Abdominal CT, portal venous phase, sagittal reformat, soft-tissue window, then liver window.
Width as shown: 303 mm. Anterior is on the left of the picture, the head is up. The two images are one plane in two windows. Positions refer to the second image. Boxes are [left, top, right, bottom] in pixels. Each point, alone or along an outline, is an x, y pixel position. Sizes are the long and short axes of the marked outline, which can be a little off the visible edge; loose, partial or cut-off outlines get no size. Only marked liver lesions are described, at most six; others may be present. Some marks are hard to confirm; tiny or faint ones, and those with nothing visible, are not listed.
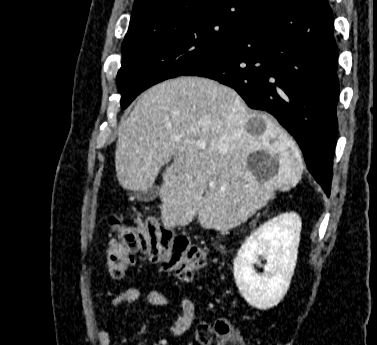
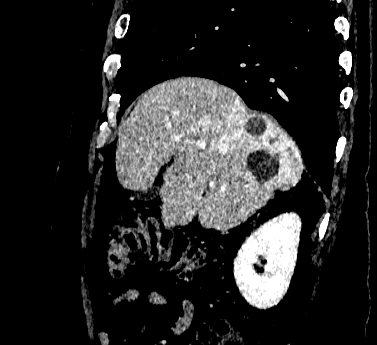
- Findings: Two marked liver lesions are seen on this plane. (1) Rounded hypoattenuating focal lesion, 27 by 26 mm, in the right lobe, toward the back, outline 259,149 263,149 264,151 273,154 274,156 277,157 278,161 278,168 275,175 270,177 268,180 262,182 257,180 247,166 248,157 250,154 254,151 258,151. (2) 18 by 16 mm rounded hypoattenuating, poorly enhancing lesion in the right hepatic lobe, toward the back, outline 251,117 261,117 265,122 265,129 259,136 252,136 248,134 246,131 245,127 246,123.
- Appearance: Lesion 1 measures about 30 HU against about 120 HU in the liver around it. Its margin is well defined.
- Impression: Multiple liver lesions in the right lobe, up to 2.7 cm here.